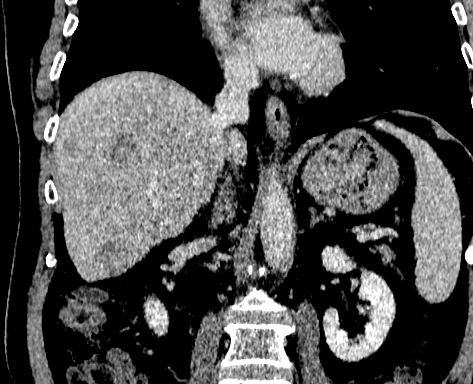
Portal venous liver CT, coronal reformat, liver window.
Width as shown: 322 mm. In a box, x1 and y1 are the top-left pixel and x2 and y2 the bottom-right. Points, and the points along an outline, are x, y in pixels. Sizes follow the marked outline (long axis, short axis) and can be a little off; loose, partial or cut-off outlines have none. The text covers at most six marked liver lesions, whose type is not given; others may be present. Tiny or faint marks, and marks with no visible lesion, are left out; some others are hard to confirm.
{"findings": "This plane shows at least two marked liver lesions. (1) 24 by 23 mm rounded slightly hypoattenuating lesion in the right liver lobe, subcapsular, within x1=95 y1=241 x2=128 y2=273. (2) Round hypoattenuating lesion, 23 by 22 mm, in the right liver lobe, within x1=108 y1=132 x2=138 y2=163.", "appearance": "Lesion 1 measures about 65 HU against about 80 HU in the liver around it.", "impression": "Multiple liver lesions in the right lobe, up to 2.4 cm here."}